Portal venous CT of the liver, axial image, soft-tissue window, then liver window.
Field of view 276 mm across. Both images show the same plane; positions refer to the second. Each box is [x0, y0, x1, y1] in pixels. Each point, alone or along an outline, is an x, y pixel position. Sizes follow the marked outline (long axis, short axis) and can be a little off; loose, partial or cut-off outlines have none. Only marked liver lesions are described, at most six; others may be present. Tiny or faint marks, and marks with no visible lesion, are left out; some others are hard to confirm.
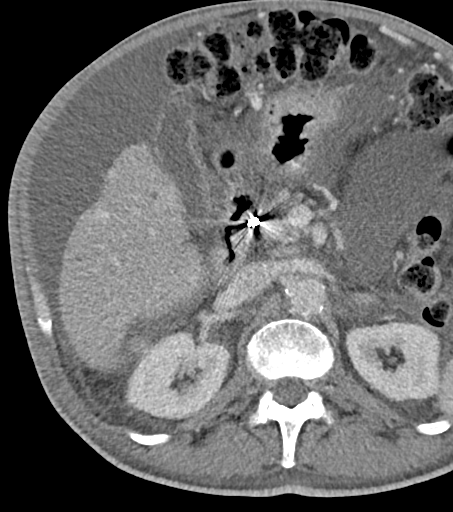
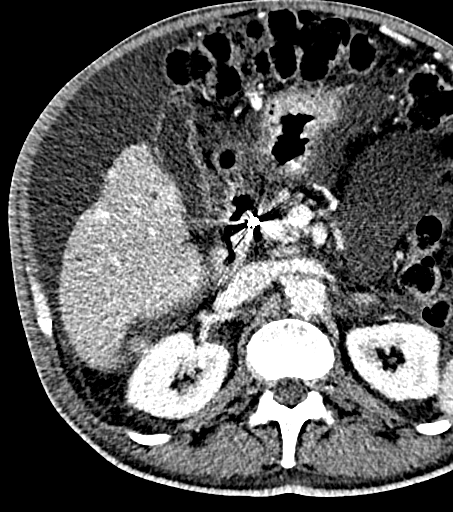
On this image: A hyperattenuating focal lesion is seen in the right hepatic lobe; it measures about 8 by 6 mm on this slice. It lies within [95, 210, 106, 219].
Conclusion: Hyperattenuating focal lesion in the right hepatic lobe, up to 8 mm here.